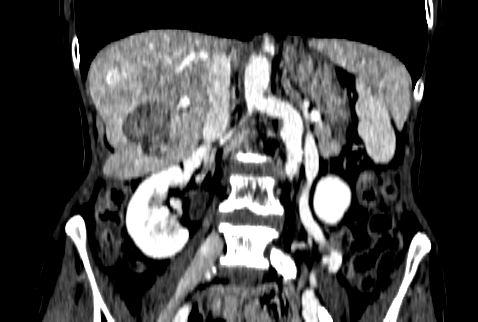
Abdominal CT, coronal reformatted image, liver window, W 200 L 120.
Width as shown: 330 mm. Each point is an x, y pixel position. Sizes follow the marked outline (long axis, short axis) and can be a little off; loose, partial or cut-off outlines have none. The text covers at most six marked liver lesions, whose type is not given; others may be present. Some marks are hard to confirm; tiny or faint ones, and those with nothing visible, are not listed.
{"findings": "There is a hypoattenuating mass lesion in the right liver lobe, measuring about 41 x 35 mm.", "appearance": "It measures about 95 HU against about 140 HU in the liver around it. Its attenuation is heterogeneous, from about 65 to 120 HU.", "impression": "Hypoattenuating mass lesion in the right liver lobe, up to 4.1 cm here."}